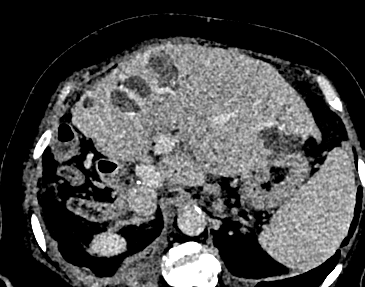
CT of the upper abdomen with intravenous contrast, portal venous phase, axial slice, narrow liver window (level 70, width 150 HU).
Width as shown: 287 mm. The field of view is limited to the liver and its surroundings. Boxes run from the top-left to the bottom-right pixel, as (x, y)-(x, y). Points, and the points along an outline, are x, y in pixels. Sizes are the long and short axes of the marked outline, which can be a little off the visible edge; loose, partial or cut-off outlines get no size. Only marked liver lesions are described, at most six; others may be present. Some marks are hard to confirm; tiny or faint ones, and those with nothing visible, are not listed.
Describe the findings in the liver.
Four focal liver lesions are marked on this slice. (1) 3.2 x 2.6 cm hypoattenuating mass in the liver, outline (131, 76) (138, 76) (142, 78) (149, 87) (149, 93) (140, 101) (138, 110) (121, 110) (112, 103) (111, 93) (118, 87) (118, 84) (120, 82). (2) Hypoattenuating, poorly enhancing mass, 3.4 x 2.6 cm, in the liver, outline (273, 127) (286, 128) (291, 132) (299, 135) (301, 137) (301, 144) (299, 149) (296, 152) (284, 154) (276, 159) (269, 159) (269, 151) (265, 147) (263, 140) (260, 137) (260, 132). (3) 3.0 x 1.8 cm oval poorly enhancing, hypoattenuating lesion in the liver, outline (160, 53) (167, 55) (177, 70) (176, 83) (173, 86) (161, 85) (157, 77) (148, 66) (150, 57). (4) Hypoattenuating lesion, 0.9 cm, in the liver, within (83, 98)-(93, 107). At this size, lesion 4 is too small to characterize.
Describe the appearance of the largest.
Lesion 1's attenuation is about 45 HU; the adjacent liver is about 85 HU. It is partially enhancing, ranging from about 30 to 105 HU.